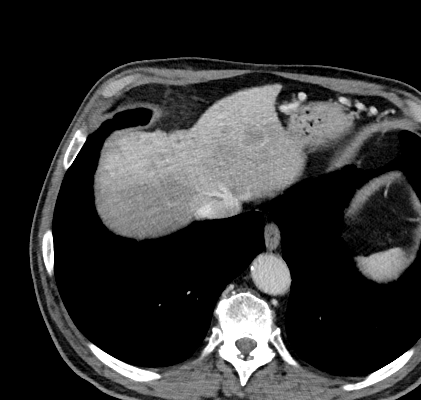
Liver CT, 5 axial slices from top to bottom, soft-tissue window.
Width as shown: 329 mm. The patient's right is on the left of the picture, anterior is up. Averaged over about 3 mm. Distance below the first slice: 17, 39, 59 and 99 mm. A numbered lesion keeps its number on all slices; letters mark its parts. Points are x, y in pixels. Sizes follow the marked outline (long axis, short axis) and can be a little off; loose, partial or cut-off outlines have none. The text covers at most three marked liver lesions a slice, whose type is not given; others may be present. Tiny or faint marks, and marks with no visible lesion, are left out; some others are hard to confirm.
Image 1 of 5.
(1) A round lesion is seen in the left lobe; it measures about 16 x 15 mm on this slice.
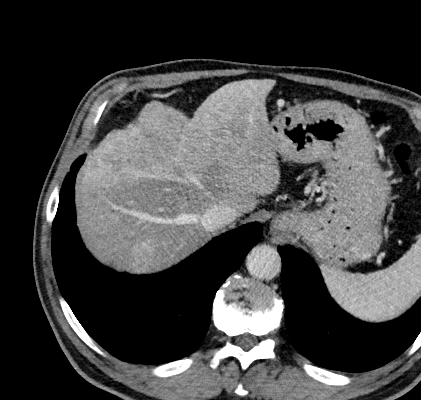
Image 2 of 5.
There are at least three marked areas on this slice; they are parts of at least two liver lesions. (2a) Large part, in the liver, at (158, 139). (2b) Part, in the left hepatic lobe, at (237, 126). (3) 22 x 19 mm hyperattenuating focal lesion in the right liver lobe, toward the back, at (143, 257).
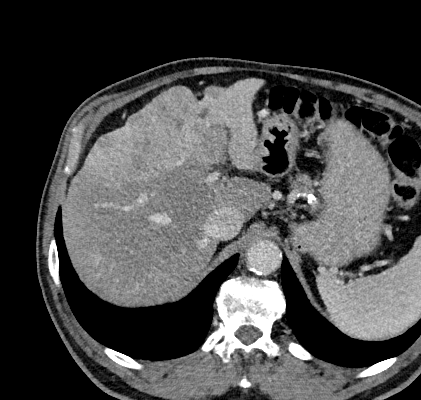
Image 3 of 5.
This slice shows at least three marked areas, which belong to at least two liver lesions. (2a) Large nearly isoattenuating part in the liver, at (154, 140). (2b) Part, in the left hepatic lobe, at (213, 136). (4) Hypoattenuating lesion, 8 mm, in the left hepatic lobe, at (203, 113). Lesion 4 is too small to characterize. Part 2a's attenuation is about 95 HU; the adjacent liver is about 90 HU.
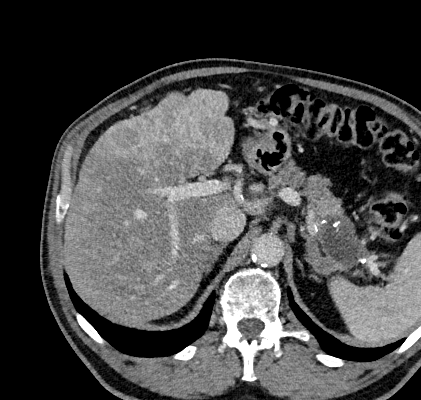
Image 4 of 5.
One marked liver lesion appears as three separate parts on this slice. (2a) Large part, mostly in the right hepatic lobe, at (105, 166). (2b) Part, in the liver, subcapsular, at (175, 101). (2c) Part, in the left hepatic lobe, at (215, 130).
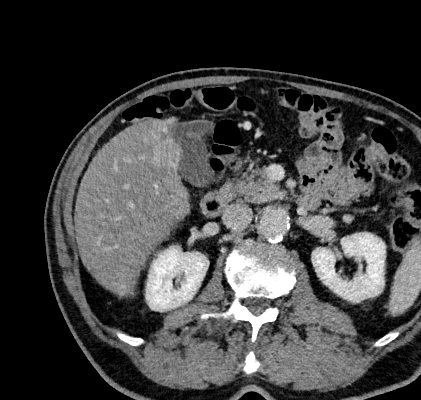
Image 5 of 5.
(5) A hyperattenuating lesion is seen in the liver. It measures about 95 HU against about 70 HU in the liver around it. It lies at (165, 153).
Conclusion: Five marked liver lesions are seen on these slices in both lobes.